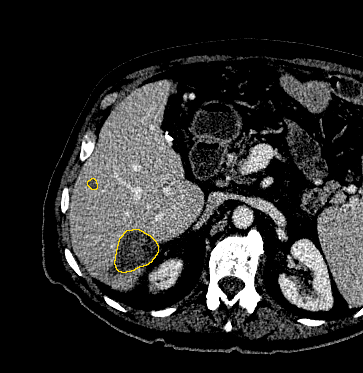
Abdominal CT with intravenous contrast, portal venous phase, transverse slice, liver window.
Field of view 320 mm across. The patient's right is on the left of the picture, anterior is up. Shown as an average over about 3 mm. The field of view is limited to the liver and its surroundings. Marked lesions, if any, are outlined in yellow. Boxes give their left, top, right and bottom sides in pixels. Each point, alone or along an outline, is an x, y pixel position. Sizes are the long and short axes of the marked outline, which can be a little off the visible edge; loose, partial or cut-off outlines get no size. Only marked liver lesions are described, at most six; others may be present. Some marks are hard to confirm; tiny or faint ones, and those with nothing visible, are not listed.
{"findings": "Two focal liver lesions are marked on this slice. (1) 41 x 34 mm hypoattenuating mass in the right hepatic lobe, toward the back, at (135, 249). (2) Hypoattenuating lesion, 9 x 7 mm, in the right lobe, at (92, 183).", "appearance": "Lesion 1's attenuation is about 35 HU; the adjacent liver is about 90 HU. It is well defined.", "impression": "Multiple liver lesions in the right lobe, up to 4.1 cm here."}